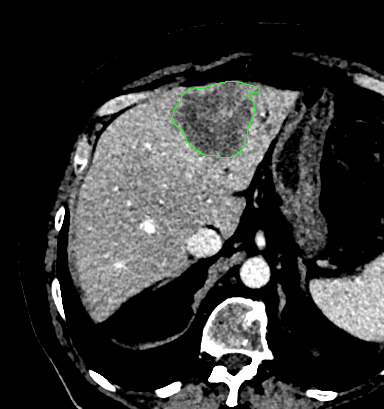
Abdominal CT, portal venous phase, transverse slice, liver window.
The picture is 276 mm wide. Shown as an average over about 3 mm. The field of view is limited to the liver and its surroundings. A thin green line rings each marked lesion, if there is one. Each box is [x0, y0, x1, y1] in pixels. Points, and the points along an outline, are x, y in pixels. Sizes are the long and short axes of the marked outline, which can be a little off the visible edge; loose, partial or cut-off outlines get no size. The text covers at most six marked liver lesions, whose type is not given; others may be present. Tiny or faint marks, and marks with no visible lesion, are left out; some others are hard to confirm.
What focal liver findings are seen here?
This slice shows a hypoattenuating lesion in the left lobe, about 65 by 53 mm.
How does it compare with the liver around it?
It is hypoattenuating to the liver parenchyma by about 40 HU (60 versus 100 HU).